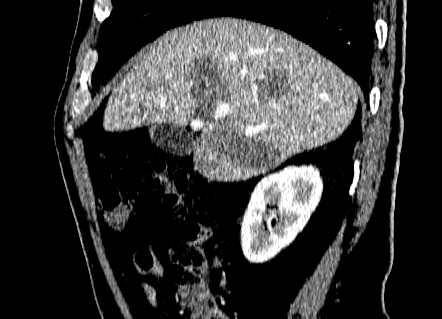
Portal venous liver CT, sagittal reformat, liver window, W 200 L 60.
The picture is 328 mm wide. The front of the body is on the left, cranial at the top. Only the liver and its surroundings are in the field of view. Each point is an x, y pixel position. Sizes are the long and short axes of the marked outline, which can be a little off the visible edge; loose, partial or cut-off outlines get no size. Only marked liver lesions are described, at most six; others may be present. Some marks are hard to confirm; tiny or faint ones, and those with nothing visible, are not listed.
On this image: This plane shows three marked liver lesions. (1) Poorly enhancing, hypoattenuating lesion in the right lobe, at (228, 139). (2) 49 x 29 mm poorly enhancing, hypoattenuating mass in the right lobe, at (208, 89). (3) 28 x 22 mm hypoattenuating, poorly enhancing lesion in the right hepatic lobe, at (274, 84). Lesion 1 is hypoattenuating to the liver parenchyma by about 30 HU (50 versus 80 HU).
Impression: Three liver lesions in the right lobe on this plane. All are hypoattenuating to the liver.